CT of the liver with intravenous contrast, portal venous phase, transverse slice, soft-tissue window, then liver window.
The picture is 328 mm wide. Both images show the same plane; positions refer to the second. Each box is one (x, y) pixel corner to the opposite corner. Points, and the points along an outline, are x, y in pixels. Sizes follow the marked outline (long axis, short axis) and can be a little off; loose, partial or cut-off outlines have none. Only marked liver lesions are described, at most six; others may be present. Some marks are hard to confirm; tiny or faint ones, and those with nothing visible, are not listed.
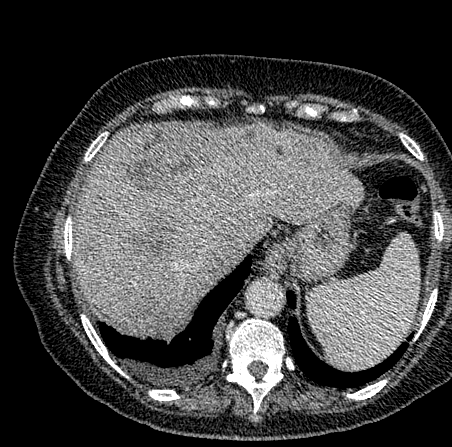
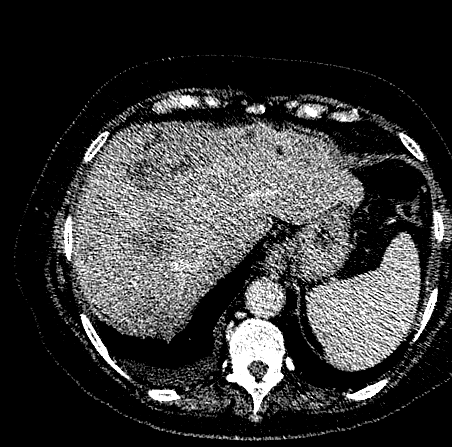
{"findings": "This slice shows at least five marked areas, which belong to at least four liver lesions. (1a) Large hypoattenuating part, in the liver, at (161, 157). (2) Hypoattenuating lesion mainly in the right lobe, at (153, 238). (3) Mildly hypoattenuating mass lesion, in the right liver lobe, toward the back, at (149, 314). (1b) 10 by 7 mm ovoid hypoattenuating part in the left hepatic lobe, outline 248,130 252,131 254,133 254,136 251,139 242,138 241,136. (4) 6 mm hypoattenuating focal lesion in the left lobe, outline 277,147 280,147 282,149 282,153 279,154 276,151. Lesion 4 is too small to characterize.", "appearance": "Part 1a is hypoattenuating to the liver parenchyma by about 20 HU (65 versus 85 HU).", "impression": "Multiple liver lesions in both lobes. All are hypoattenuating to the liver."}